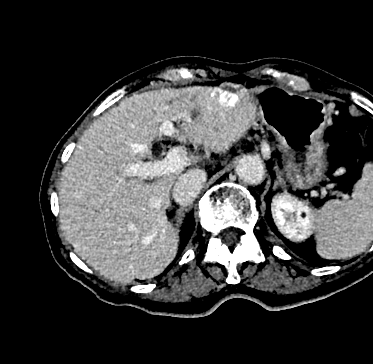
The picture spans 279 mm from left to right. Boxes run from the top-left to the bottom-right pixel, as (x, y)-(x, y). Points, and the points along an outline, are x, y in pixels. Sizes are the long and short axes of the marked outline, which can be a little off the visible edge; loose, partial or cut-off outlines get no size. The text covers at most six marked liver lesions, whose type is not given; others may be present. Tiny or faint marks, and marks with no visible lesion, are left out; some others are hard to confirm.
CT abdomen with intravenous contrast, portal venous phase, axial image, liver window.
Findings: This slice shows at least two marked liver lesions. (1) Hyperattenuating lesion in the left liver lobe, subcapsular, at (229, 97). (2) 0.9 cm hypoattenuating lesion in the liver, within (190, 110)-(200, 119). At this size, lesion 2 is too small to characterize. Lesion 1 is hyperattenuating to the liver parenchyma by about 30 HU (135 versus 105 HU).
Summary: Multiple liver lesions.